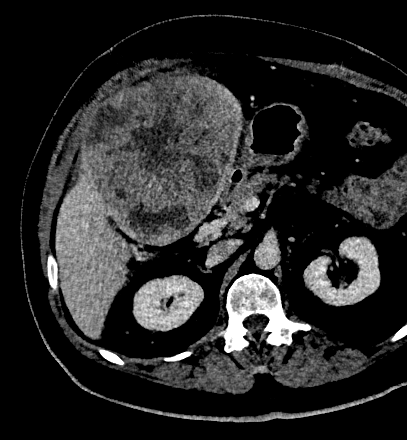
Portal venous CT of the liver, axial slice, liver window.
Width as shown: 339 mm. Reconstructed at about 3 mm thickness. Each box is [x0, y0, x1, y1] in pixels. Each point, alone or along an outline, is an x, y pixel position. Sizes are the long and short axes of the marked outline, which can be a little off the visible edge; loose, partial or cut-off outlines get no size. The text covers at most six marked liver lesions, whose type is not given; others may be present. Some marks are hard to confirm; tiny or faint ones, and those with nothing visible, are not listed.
- Findings: There is a hypoattenuating lesion in the liver, abutting the liver capsule, measuring about 148 by 128 mm.
- Appearance: It measures about 60 HU against about 100 HU in the liver around it. It is partially enhancing, ranging from about 20 to 90 HU.
- Position: Its edge follows 165,76 192,76 216,83 232,95 243,123 236,139 236,153 231,160 231,180 226,193 191,232 171,242 144,244 124,234 100,211 96,202 96,185 85,161 85,137 101,106 132,85.
- Impression: Hypoattenuating lesion, 14.8 cm, in the liver.